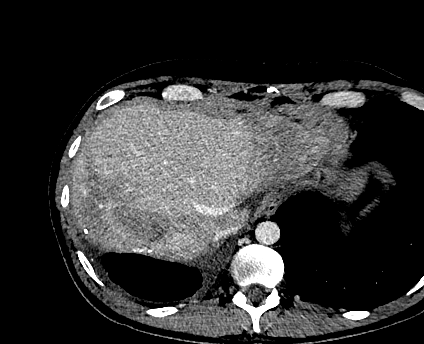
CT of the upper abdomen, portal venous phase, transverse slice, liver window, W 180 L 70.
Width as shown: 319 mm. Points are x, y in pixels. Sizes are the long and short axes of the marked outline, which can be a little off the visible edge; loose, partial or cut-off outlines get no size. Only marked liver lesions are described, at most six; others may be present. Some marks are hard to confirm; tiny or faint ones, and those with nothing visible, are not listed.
FINDINGS: One marked liver lesion appears as two separate parts on this slice. (1a) Ovoid hypoattenuating part, 45 by 25 mm, in the right lobe, toward the back, at (148, 227). (1b) Hypoattenuating part in the right hepatic lobe, at (91, 209). Part 1a's attenuation is about 65 HU; the adjacent liver is about 85 HU.